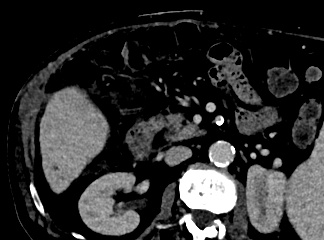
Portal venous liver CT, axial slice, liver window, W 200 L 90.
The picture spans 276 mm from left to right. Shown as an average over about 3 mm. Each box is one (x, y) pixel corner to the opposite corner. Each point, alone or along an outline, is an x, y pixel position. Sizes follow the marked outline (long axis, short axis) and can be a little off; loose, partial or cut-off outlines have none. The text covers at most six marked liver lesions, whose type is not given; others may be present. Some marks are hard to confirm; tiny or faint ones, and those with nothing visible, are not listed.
- Findings: Hypoattenuating lesion in the liver, about 5 mm. It is too small to characterize.
- Position: Its bounding box is (52, 165) to (58, 170).
- Impression: Hypoattenuating lesion in the liver, up to 5 mm here.